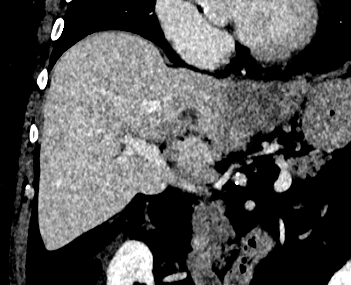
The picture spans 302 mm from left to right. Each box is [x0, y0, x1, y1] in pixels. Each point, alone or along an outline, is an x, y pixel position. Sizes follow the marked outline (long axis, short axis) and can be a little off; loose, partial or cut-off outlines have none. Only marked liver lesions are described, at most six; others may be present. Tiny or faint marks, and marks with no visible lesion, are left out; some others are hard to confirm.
CT of the upper abdomen, coronal reconstruction, narrow liver window (level 90, width 160 HU).
On this image: Two marked liver lesions are seen on this plane. (1) Large hypoattenuating mass in the left liver lobe, subcapsular, at (248, 106). (2) Lobulated hypoattenuating mass in the liver, at (187, 118). Lesion 1's attenuation is about 70 HU; the adjacent liver is about 110 HU.
Conclusion: Multiple liver lesions.